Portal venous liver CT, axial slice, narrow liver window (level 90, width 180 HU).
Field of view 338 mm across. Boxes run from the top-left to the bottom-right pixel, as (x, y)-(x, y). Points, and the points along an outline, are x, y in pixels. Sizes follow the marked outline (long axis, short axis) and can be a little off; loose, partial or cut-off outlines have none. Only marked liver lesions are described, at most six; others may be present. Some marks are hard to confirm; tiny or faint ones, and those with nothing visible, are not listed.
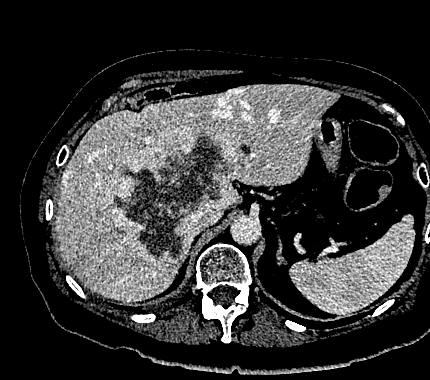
Findings: A large hypoattenuating mass is seen in the liver. It is hypoattenuating to the liver parenchyma by about 65 HU (50 versus 115 HU). It enhances only in part, measuring from about 15 to 125 HU. It lies at (162, 195).
Impression: Large hypoattenuating mass in the liver on this slice.